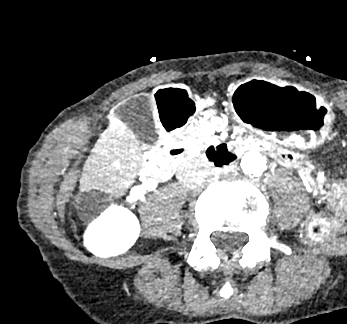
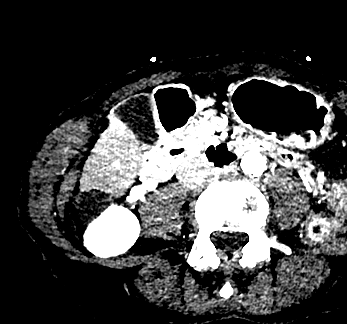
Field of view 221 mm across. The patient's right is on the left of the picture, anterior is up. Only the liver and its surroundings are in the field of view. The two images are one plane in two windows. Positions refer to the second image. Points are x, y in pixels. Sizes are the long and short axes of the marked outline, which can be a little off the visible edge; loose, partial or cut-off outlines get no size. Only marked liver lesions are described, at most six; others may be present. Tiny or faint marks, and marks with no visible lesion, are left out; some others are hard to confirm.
CT of the upper abdomen, portal venous phase, transverse slice, shown in an abdominal window and a narrow liver window.
FINDINGS: Oval lesion in the right lobe, abutting the liver capsule, about 25 x 18 mm. It is partially enhancing, ranging from about 0 to 75 HU.
Summary: Oval lesion in the right lobe, up to 2.5 cm here.